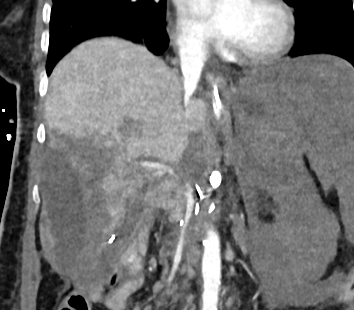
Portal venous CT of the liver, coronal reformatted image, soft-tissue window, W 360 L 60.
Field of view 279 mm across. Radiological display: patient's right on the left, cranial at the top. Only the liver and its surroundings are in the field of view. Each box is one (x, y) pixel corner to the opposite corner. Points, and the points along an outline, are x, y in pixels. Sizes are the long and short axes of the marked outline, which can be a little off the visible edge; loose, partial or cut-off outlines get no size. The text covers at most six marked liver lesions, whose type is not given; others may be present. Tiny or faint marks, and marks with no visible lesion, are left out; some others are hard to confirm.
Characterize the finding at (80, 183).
Large hypoattenuating lesion in the right hepatic lobe, subcapsular. It is hypoattenuating to the liver parenchyma by about 80 HU (40 versus 120 HU). It is partially enhancing, ranging from about 15 to 85 HU.
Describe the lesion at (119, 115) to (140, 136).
Hypoattenuating lesion in the right lobe, about 20 by 16 mm. It is hypoattenuating to the liver parenchyma by about 40 HU (75 versus 115 HU).